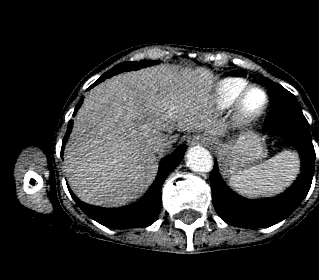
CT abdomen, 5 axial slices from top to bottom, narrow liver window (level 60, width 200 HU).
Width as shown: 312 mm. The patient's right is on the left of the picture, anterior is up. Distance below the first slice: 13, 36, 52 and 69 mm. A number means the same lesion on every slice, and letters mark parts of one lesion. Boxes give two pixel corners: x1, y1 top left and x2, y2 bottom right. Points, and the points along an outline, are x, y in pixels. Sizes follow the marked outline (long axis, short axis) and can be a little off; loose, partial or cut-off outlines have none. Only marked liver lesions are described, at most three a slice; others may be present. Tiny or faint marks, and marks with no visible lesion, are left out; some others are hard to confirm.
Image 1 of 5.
(1) This slice shows a slightly hypoattenuating lesion in the liver. This slice passes near its upper end. Its attenuation is about 55 HU; the adjacent liver is about 70 HU. Position: (146, 119).
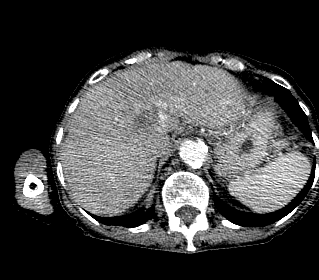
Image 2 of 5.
(1) There is a hypoattenuating lesion in the liver. It measures about 55 HU against about 80 HU in the liver around it. Position: (144, 121).
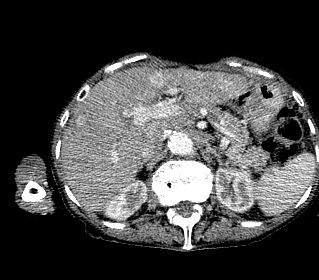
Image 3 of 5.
Two focal liver lesions are marked on this slice. (2) Hyperattenuating focal lesion, 14 x 11 mm, in the liver, within x1=150 y1=74 x2=162 y2=85. (3) Hyperattenuating focal lesion, 10 x 8 mm, in the right hepatic lobe, within x1=76 y1=116 x2=84 y2=125. Lesion 2 measures about 100 HU against about 70 HU in the liver around it.
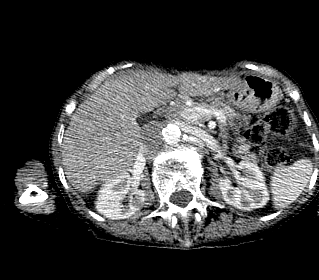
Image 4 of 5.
No liver lesion is outlined on this slice.
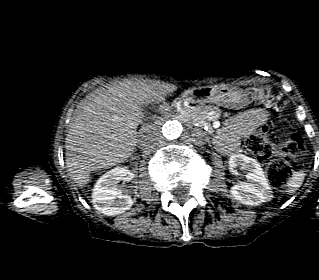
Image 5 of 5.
No focal liver lesion is marked on this slice.
Conclusion: Three marked liver lesions are seen on these slices.